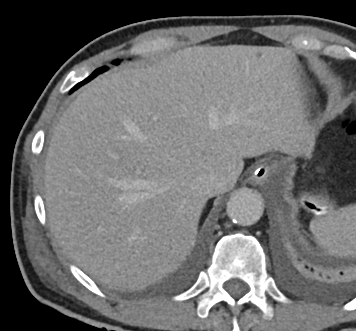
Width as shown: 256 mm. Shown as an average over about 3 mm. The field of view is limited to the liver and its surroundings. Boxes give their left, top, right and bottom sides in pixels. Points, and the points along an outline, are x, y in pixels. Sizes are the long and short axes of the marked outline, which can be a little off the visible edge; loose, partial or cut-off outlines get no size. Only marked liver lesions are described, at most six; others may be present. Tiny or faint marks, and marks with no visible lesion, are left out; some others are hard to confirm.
Portal venous abdominal CT, axial image, soft-tissue window.
{"findings": "There is a hypoattenuating focal lesion in the left hepatic lobe, measuring about 4 mm. At this size it is too small to characterize.", "position": "Its bounding box is left=256, top=52, right=261, bottom=57.", "impression": "Hypoattenuating focal lesion in the left hepatic lobe, 4 mm on this slice."}